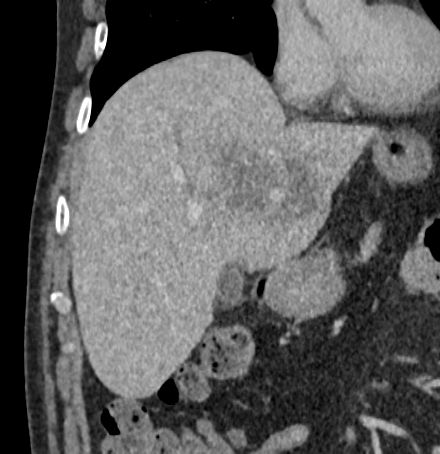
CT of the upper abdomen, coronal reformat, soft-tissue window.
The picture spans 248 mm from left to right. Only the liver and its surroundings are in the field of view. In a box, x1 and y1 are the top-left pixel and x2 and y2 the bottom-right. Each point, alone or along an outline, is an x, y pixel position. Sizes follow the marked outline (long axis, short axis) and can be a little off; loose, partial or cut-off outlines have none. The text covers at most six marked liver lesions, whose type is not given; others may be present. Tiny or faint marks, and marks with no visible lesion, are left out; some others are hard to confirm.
Description: Large hypoattenuating lesion mostly in the left hepatic lobe. It is hypoattenuating to the liver parenchyma by about 35 HU (60 versus 95 HU). It is heterogeneous, ranging from about 25 to 100 HU. Location on the image: (289, 192).
IMPRESSION: Large hypoattenuating lesion mostly in the left hepatic lobe.